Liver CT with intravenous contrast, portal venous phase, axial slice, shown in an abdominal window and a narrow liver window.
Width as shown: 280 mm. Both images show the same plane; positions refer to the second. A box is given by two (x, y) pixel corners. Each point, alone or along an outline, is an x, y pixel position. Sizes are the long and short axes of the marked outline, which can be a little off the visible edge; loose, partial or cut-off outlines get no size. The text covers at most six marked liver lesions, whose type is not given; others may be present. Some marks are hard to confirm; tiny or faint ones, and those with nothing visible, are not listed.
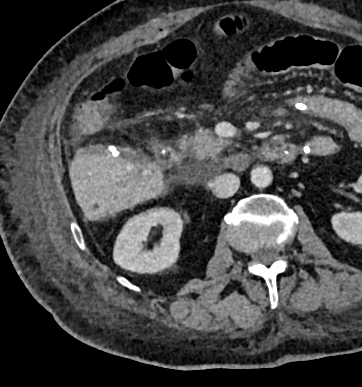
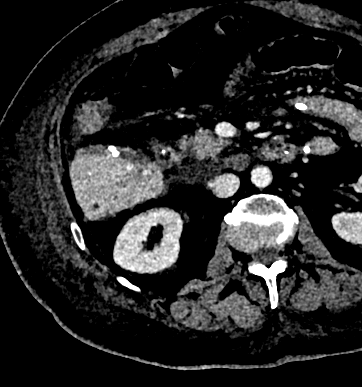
{"findings": "This slice shows a hypoattenuating focal lesion in the right hepatic lobe, about 6 mm. At this size it is too small to characterize.", "position": "(91, 203)-(99, 209).", "impression": "Hypoattenuating focal lesion, 6 mm, in the right hepatic lobe."}